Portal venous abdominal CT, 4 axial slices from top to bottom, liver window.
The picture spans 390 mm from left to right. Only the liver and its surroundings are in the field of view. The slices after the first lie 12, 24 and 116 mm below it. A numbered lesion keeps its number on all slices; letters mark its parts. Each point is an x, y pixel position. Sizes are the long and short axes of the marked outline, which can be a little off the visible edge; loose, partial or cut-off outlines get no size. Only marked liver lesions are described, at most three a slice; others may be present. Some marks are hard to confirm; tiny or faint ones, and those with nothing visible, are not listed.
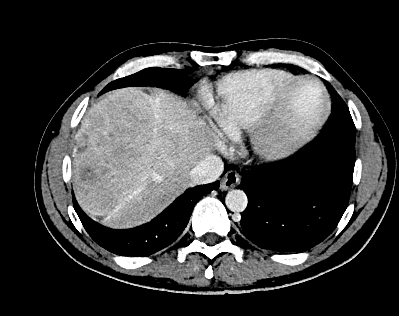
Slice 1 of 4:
(1) This slice shows an ovoid nearly isoattenuating lesion mostly in the right hepatic lobe, about 12.4 x 7.6 cm. Its attenuation is about 80 HU; the adjacent liver is about 85 HU.
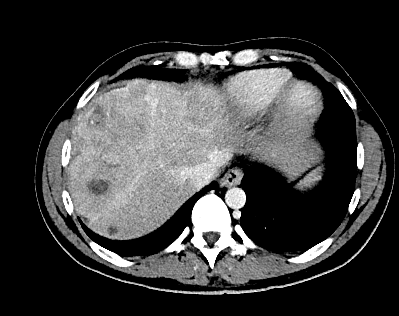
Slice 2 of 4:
At least two marked liver lesions are seen on this slice. (1) Oval nearly isoattenuating mass lesion, 13.2 x 8.1 cm, mostly in the right hepatic lobe, at (113, 141). (2) 1.0 x 0.9 cm rounded hypoattenuating lesion in the right hepatic lobe, at (112, 230). Lesion 1's attenuation is about 80 HU; the adjacent liver is about 85 HU.
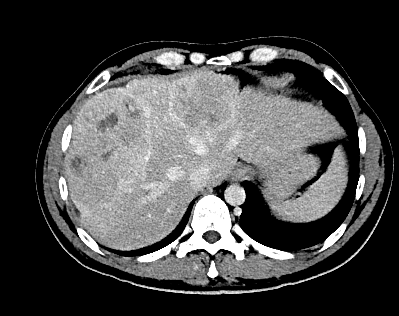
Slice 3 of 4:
This slice shows two marked liver lesions. (1) Ovoid almost isoattenuating mass lesion, 12.2 x 7.1 cm, mostly in the right hepatic lobe, at (105, 162). (3) 6.7 x 5.8 cm faintly hypoattenuating lesion mostly in the left hepatic lobe, at (202, 102).
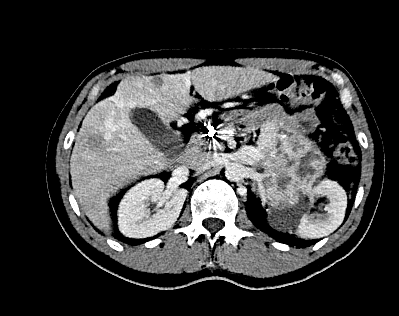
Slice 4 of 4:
Two focal liver lesions are marked on this slice. (4) Hypoattenuating lesion in the right lobe, at (93, 140). (5) 1.1 x 1.0 cm poorly enhancing, hypoattenuating lesion in the liver, at (156, 81). Lesion 4 measures about 65 HU against about 85 HU in the liver around it.
Summary: Five marked liver lesions are seen on these slices in both lobes.